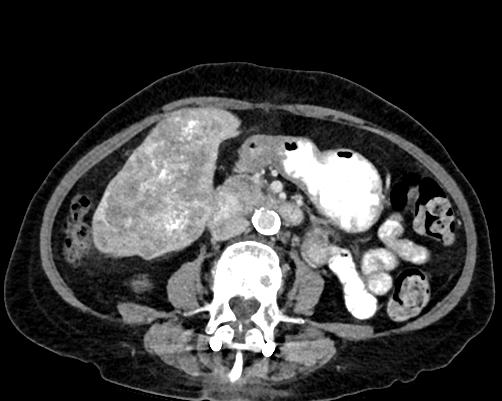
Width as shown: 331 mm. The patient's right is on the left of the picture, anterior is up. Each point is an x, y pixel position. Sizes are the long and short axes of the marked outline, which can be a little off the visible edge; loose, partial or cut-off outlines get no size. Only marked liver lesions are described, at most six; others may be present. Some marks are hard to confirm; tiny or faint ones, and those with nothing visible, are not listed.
Liver CT with intravenous contrast, portal venous phase, transverse slice, soft-tissue window, W 360 L 60.
- Findings: This slice shows a large lesion mainly in the right lobe, abutting the liver capsule.
- Appearance: It enhances unevenly, from about 80 to 175 HU.
- Position: It lies at (163, 200).
- Impression: Large lesion mainly in the right lobe.